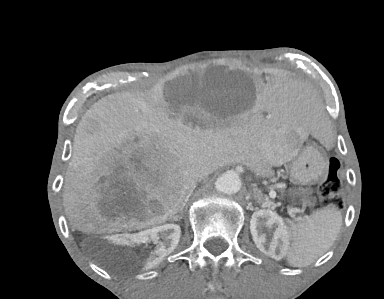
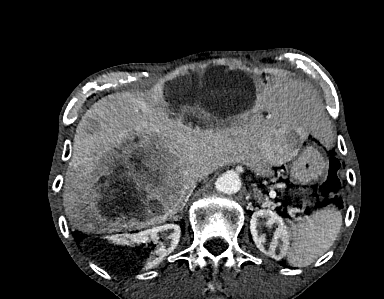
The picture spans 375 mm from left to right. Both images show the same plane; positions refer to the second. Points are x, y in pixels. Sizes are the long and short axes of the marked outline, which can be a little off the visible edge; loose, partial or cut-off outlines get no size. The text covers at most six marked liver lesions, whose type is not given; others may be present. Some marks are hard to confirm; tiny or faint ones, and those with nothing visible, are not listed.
CT of the liver with intravenous contrast, portal venous phase, axial slice, shown in an abdominal window and a narrow liver window.
{"findings": "This slice shows four marked areas, which belong to three liver lesions. (1a) 98 x 84 mm round hypoattenuating part mainly in the right lobe, at (139, 178). (2) Oval hypoattenuating, poorly enhancing lesion, 92 x 64 mm, mostly in the left hepatic lobe, at (213, 97). (3) Slightly hypoattenuating focal lesion, in the left liver lobe, at (292, 139). This slice passes near its lower end. (1b) 17 x 15 mm round slightly hypoattenuating part in the right lobe, at (91, 126).", "appearance": "Part 1a measures about 60 HU against about 95 HU in the liver around it. It enhances only in part, measuring from about 25 to 90 HU.", "impression": "Multiple liver lesions in both lobes, up to 9.8 cm here. All are hypoattenuating to the liver."}